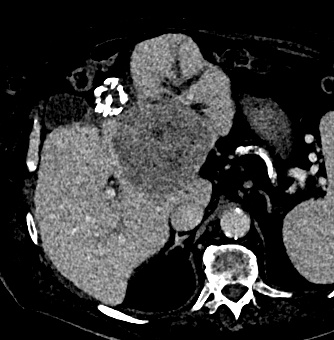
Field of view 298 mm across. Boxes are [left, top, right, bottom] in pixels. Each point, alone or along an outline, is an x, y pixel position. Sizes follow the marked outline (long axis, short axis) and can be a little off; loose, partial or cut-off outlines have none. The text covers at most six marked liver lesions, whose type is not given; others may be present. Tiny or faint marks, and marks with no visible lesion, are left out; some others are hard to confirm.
CT abdomen with intravenous contrast, portal venous phase, axial image, liver window.
A large lesion is seen in the liver, abutting the liver capsule. Location on the image: (161, 145).